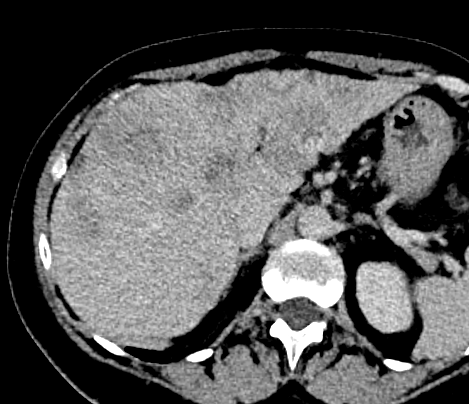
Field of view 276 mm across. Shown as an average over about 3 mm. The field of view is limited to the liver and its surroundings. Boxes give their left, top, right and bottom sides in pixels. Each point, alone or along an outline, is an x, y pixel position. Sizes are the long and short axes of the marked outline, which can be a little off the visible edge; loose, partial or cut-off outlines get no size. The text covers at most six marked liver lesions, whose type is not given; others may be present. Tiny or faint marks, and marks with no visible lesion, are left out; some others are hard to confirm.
CT of the liver, axial image, narrow liver window (level 50, width 200 HU).
Description: There are at least seven marked areas on this slice; they are parts of at least six liver lesions. (1a) Oval heterogeneous part, 42 x 30 mm, in the right lobe, toward the front, within left=95, top=108, right=162, bottom=166. (2) 26 x 21 mm hypoattenuating lesion in the liver, within left=203, top=148, right=239, bottom=186. (1b) Faintly hypoattenuating part, in the liver, subcapsular, at (223, 99). (3) Slightly hypoattenuating lesion in the right hepatic lobe, at (90, 224). (4) 13 x 10 mm hypoattenuating lesion in the right hepatic lobe, within left=172, top=193, right=193, bottom=210. (5) Slightly hypoattenuating lesion in the left hepatic lobe, at (344, 90).
Impression: Multiple liver lesions in both lobes.